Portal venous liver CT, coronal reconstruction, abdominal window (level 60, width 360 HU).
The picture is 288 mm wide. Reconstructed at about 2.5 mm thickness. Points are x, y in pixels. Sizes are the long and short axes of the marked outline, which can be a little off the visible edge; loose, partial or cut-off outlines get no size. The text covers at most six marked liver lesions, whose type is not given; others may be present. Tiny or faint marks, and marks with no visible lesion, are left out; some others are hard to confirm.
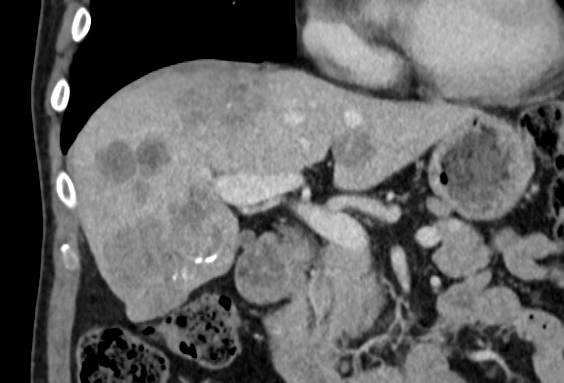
There are four marked areas on this plane; they are parts of three liver lesions. (1a) Hypoattenuating part, 74 by 55 mm, in the right liver lobe, at (152, 264). (2) 49 by 36 mm hypoattenuating lesion in the liver, at (227, 97). (1b) Lobulated poorly enhancing, hypoattenuating part in the right hepatic lobe, 38 by 28 mm overall, at (118, 163). (3) Hypoattenuating lesion, 23 by 22 mm, mainly in the left lobe, at (354, 148). Part 1a's attenuation is about 75 HU; the adjacent liver is about 105 HU. It is heterogeneous, ranging from about 50 to 110 HU.